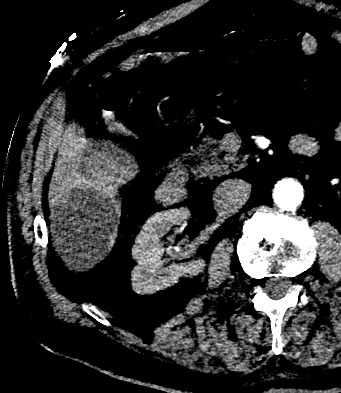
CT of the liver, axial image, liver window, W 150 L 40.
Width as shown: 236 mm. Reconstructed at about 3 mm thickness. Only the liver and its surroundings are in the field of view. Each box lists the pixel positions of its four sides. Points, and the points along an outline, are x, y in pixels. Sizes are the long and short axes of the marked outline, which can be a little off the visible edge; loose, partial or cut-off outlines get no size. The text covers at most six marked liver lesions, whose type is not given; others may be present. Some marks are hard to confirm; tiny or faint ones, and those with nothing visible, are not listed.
Description: This slice shows a hypoattenuating focal lesion in the right lobe, about 59 by 47 mm. It measures about 15 HU against about 45 HU in the liver around it. Position: left=52, top=186, right=119, bottom=270.
Summary: Hypoattenuating focal lesion in the right lobe, 5.9 cm on this slice.